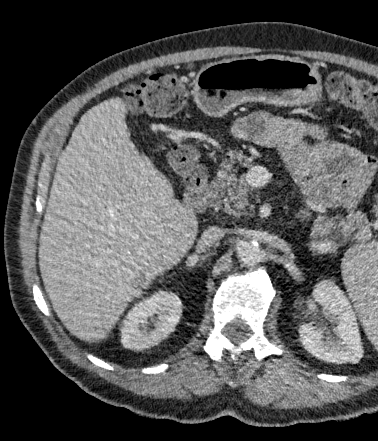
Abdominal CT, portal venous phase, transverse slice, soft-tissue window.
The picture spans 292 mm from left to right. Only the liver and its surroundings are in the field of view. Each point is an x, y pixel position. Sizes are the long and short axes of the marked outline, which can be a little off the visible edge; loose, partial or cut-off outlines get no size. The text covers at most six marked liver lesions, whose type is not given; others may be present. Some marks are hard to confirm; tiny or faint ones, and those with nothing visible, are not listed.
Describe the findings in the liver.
There is a hypoattenuating, poorly enhancing lesion in the right lobe, measuring about 13 by 10 mm.
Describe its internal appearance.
It is hypoattenuating to the liver parenchyma by about 40 HU (60 versus 100 HU).
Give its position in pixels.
It lies at (139, 282).